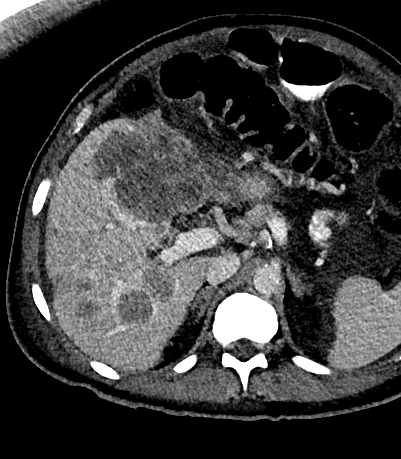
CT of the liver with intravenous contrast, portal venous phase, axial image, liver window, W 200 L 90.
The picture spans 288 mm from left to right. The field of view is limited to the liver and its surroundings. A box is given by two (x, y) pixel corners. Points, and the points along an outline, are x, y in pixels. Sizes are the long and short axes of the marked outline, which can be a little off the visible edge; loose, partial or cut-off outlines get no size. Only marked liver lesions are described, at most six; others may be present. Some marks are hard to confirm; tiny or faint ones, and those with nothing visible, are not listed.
This slice shows four marked liver lesions. (1) Poorly enhancing, hypoattenuating mass, 86 by 67 mm, in the liver, within (91, 130)-(208, 223). (2) Lobulated hypoattenuating lesion, 46 by 26 mm overall, in the right hepatic lobe, toward the back, outline (152, 269) (160, 270) (170, 279) (172, 283) (172, 292) (170, 296) (165, 299) (160, 299) (157, 297) (152, 299) (152, 311) (147, 320) (140, 322) (123, 321) (117, 309) (117, 304) (120, 296) (132, 291) (146, 291) (148, 289) (148, 285) (145, 276) (147, 272). (3) Hypoattenuating lesion, 16 by 13 mm, in the right hepatic lobe, posteriorly, within (76, 301)-(97, 317). (4) Hypoattenuating lesion, in the right lobe, at (85, 285). It is larger on the slices above. Lesion 1 measures about 55 HU against about 105 HU in the liver around it.